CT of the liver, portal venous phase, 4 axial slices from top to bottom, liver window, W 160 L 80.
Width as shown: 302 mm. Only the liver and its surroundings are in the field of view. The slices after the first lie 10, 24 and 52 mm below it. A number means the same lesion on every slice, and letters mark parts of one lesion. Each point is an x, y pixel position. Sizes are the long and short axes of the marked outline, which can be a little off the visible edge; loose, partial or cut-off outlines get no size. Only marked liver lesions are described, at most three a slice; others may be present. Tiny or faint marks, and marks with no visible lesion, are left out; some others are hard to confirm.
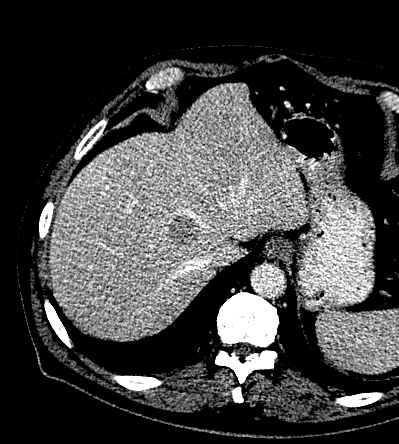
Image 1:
(1) This slice shows a hypoattenuating lesion in the liver, about 23 by 22 mm. It measures about 75 HU against about 100 HU in the liver around it.
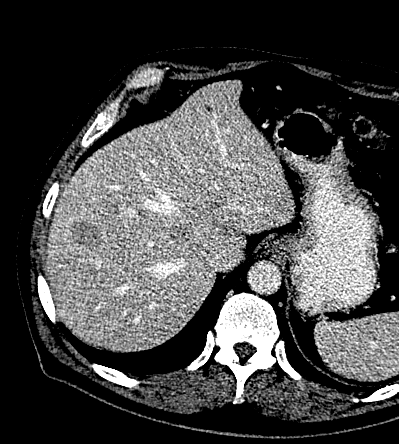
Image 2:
Three focal liver lesions are marked on this slice. (2) Hypoattenuating focal lesion in the right lobe, at (83, 233). It is larger on the slices below. (1) Hypoattenuating lesion, in the liver, at (182, 231). This slice passes near its lower end. (3) 3 mm hypoattenuating lesion in the left liver lobe, at (208, 108). Lesion 3 is too small to characterize. Lesion 2 is hypoattenuating to the liver parenchyma by about 20 HU (80 versus 100 HU).
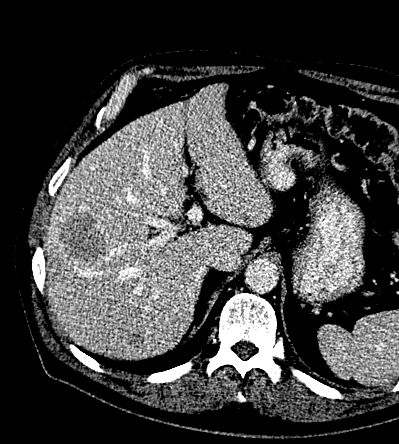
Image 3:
This slice shows at least two marked liver lesions. (2) 39 by 33 mm hypoattenuating mass in the right liver lobe, at (80, 235). (4) Round hypoattenuating focal lesion, 12 by 11 mm, in the right lobe, at (136, 339). Lesion 2 is hypoattenuating to the liver parenchyma by about 25 HU (75 versus 100 HU).
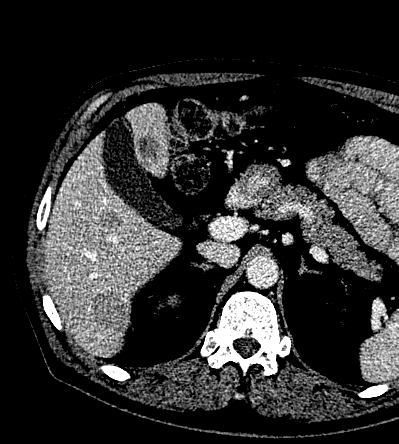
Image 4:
Three focal liver lesions are marked on this slice. (5) 31 by 25 mm hypoattenuating lesion in the right lobe, at (109, 310). (6) 21 by 19 mm hypoattenuating lesion in the liver, at (149, 149). (7) 16 by 12 mm hypoattenuating focal lesion in the right lobe, at (109, 220). Lesion 5 is hypoattenuating to the liver parenchyma by about 20 HU (75 versus 95 HU).
Impression: These slices show seven marked liver lesions in both lobes. The largest spans 37 mm transverse, 36 mm anteroposterior and 36 mm craniocaudal, volume about 23 mL.